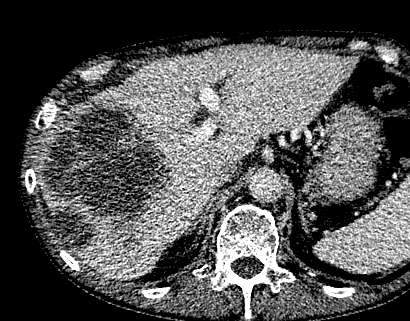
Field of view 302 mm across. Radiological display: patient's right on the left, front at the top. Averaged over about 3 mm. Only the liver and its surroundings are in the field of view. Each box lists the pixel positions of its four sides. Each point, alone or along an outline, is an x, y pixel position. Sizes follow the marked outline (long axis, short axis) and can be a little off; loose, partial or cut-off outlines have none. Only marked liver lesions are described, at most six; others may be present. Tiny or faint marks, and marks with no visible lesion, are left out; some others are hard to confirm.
Liver CT, axial image, liver window.
This slice shows two marked areas that join into one lesion outside it. (1a) 93 by 88 mm hypoattenuating part in the right liver lobe, within left=41, top=103, right=167, bottom=226. (1b) 34 by 23 mm oval hypoattenuating part in the right lobe, toward the back, within left=50, top=208, right=93, bottom=247. Part 1a is hypoattenuating to the liver parenchyma by about 50 HU (35 versus 85 HU).